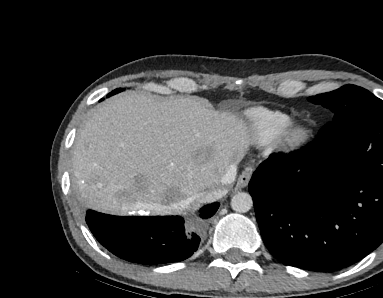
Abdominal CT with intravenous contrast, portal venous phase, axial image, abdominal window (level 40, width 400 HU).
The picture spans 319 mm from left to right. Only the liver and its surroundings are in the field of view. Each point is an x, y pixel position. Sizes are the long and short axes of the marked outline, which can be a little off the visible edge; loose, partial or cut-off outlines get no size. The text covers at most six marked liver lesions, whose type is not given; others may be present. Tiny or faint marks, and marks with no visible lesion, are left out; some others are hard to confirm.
Findings: Four focal liver lesions are marked on this slice. (1) Lobulated hypoattenuating lesion, 33 x 17 mm overall, in the right lobe, posteriorly, at (141, 184). (2) 24 x 19 mm hypoattenuating, poorly enhancing lesion in the right lobe, posteriorly, at (172, 193). (3) Ovoid hypoattenuating focal lesion, 21 x 15 mm, in the liver, at (203, 155). (4) Hypoattenuating focal lesion, in the right lobe, at (92, 180). Lesion 1's attenuation is about 65 HU; the adjacent liver is about 95 HU. Its outline is notched, as when neighboring lesions touch.
IMPRESSION: Multiple liver lesions, up to 3.3 cm here. All are hypoattenuating to the liver.